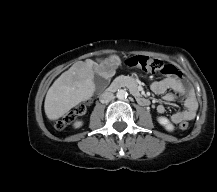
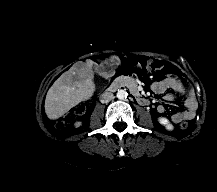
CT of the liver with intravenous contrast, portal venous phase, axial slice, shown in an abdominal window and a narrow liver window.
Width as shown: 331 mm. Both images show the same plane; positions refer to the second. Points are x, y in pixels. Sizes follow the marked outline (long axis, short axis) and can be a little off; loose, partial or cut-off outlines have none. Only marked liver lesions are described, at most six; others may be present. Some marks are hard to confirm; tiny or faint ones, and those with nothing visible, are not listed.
On this image: This slice shows three marked areas that join into one lesion outside it. (1a) Ovoid hypoattenuating part in the liver, at (108, 66). It is larger on the slices above. (1b) Hypoattenuating part, in the right liver lobe, at (75, 77). This slice passes near its lower end. (1c) Faintly hypoattenuating part in the liver, at (79, 66). It is larger on the slices above. Part 1a's attenuation is about 65 HU; the adjacent liver is about 105 HU.